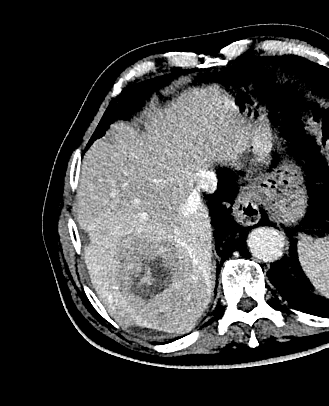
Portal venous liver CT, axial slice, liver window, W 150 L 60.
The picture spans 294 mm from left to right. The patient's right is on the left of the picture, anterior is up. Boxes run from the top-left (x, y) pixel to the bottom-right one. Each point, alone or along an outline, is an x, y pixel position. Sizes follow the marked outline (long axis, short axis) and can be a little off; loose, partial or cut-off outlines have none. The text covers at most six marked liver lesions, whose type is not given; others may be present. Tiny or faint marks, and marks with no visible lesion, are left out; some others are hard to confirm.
Two marked liver lesions are seen on this slice. (1) Ovoid slightly hypoattenuating mass, 95 x 67 mm, in the right hepatic lobe, within (115, 234) to (207, 328). (2) Hypoattenuating focal lesion, in the right lobe, at (84, 237). Lesion 1 is hypoattenuating to the liver parenchyma by about 15 HU (75 versus 90 HU).